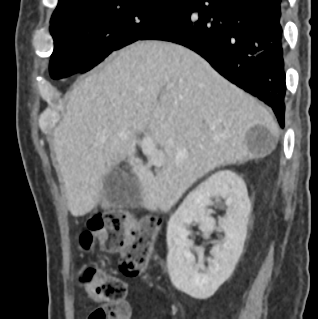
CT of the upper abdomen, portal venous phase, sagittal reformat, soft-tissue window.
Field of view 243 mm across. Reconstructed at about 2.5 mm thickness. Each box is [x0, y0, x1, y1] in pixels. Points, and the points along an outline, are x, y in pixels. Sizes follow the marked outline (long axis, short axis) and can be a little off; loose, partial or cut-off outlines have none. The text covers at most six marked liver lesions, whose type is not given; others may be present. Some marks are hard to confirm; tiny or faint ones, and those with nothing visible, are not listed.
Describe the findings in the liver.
There is a hypoattenuating focal lesion in the right hepatic lobe, toward the back, subcapsular, measuring about 2.4 x 2.3 cm.
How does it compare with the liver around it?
Its attenuation is about 40 HU; the adjacent liver is about 105 HU. It is well circumscribed.
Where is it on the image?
Position: [245, 124, 275, 153].